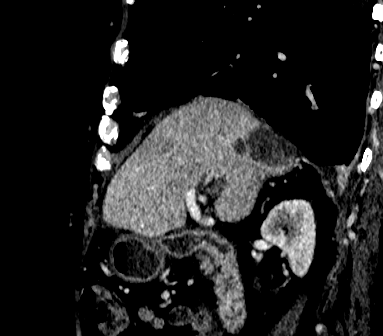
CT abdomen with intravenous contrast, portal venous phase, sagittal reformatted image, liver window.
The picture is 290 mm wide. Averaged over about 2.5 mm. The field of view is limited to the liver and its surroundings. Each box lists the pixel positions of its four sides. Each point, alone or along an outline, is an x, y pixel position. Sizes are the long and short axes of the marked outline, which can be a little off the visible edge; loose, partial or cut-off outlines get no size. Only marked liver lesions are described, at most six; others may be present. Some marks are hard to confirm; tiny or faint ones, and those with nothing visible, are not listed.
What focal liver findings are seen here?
This plane shows a hypoattenuating, poorly enhancing mass in the right hepatic lobe, posteriorly, subcapsular, about 4.7 x 2.8 cm.
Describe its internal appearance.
It measures about 45 HU against about 100 HU in the liver around it. Its margin is well defined.
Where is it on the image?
Outline: (262, 126) (271, 128) (281, 138) (286, 140) (294, 149) (293, 158) (286, 166) (273, 167) (258, 162) (257, 160) (254, 160) (252, 158) (250, 153) (244, 146) (242, 151) (233, 150) (234, 144) (238, 142) (238, 138) (242, 138) (245, 140) (250, 131) (254, 128).